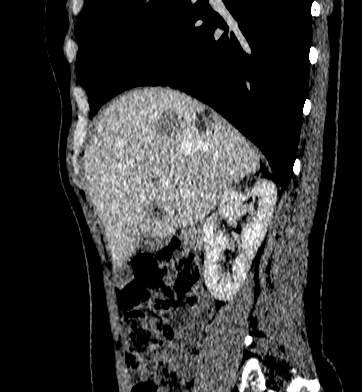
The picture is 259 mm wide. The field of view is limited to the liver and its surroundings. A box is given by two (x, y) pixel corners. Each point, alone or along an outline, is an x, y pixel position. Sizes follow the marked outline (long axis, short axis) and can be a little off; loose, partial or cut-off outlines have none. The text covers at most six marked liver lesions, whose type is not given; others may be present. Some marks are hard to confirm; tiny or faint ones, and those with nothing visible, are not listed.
CT of the liver with intravenous contrast, portal venous phase, sagittal reformatted image, liver window, W 160 L 80.
Three focal liver lesions are marked on this plane. (1) Round hypoattenuating lesion, 20 by 20 mm, in the liver, outline (168, 109) (175, 110) (182, 117) (182, 129) (175, 136) (168, 136) (167, 134) (159, 132) (156, 126) (156, 121) (159, 118) (160, 114). (2) 18 by 14 mm oval hypoattenuating, poorly enhancing focal lesion in the right lobe, outline (202, 109) (209, 109) (213, 116) (206, 129) (202, 132) (199, 132) (192, 125) (192, 120) (195, 113). (3) Round hypoattenuating lesion, 14 by 12 mm, in the liver, outline (150, 202) (157, 202) (162, 206) (165, 211) (163, 217) (153, 218) (147, 214) (146, 209). Lesion 1 is hypoattenuating to the liver parenchyma by about 30 HU (75 versus 105 HU).